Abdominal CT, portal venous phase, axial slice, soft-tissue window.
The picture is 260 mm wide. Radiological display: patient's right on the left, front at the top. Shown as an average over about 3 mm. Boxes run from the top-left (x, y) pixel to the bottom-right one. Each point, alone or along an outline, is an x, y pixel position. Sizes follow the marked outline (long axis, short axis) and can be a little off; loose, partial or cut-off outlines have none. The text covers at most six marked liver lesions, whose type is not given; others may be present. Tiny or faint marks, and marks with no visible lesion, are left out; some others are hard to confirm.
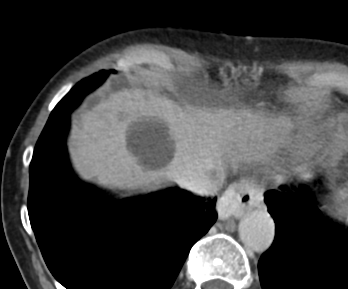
- Findings: This slice shows two marked liver lesions. (1) Round hypoattenuating focal lesion, 4.2 x 3.5 cm, in the liver, within (126, 116) to (174, 169). (2) 0.8 cm hypoattenuating lesion in the liver, within (117, 111) to (127, 120). Lesion 2 is too small to characterize.
- Appearance: Lesion 1 is hypoattenuating to the liver parenchyma by about 85 HU (10 versus 95 HU). Its margin is well defined.
- Impression: Two liver lesions, the largest 4.2 cm on this slice.